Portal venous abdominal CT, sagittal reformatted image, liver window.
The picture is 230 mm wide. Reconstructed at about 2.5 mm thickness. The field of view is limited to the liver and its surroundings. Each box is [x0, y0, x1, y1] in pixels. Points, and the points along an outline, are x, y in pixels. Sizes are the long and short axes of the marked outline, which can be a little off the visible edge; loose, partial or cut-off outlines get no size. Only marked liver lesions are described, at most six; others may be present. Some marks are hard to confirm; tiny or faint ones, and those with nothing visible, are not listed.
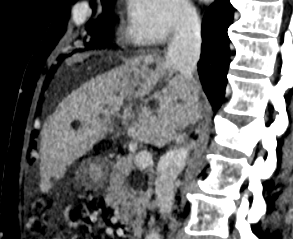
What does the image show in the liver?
This plane shows at least three marked areas, which belong to at least two liver lesions. (1a) Hypoattenuating part, mostly in the left hepatic lobe, at (135, 99). (2) 9 mm hypoattenuating focal lesion in the left lobe, outline 73,120 78,120 80,122 80,126 78,129 75,130 72,128 71,122. (1b) 5 mm hypoattenuating part in the liver, within [150, 64, 155, 69]. Lesion 2 is too small to characterize.
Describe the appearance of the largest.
Part 1a is hypoattenuating to the liver parenchyma by about 20 HU (65 versus 85 HU). It is partially enhancing, ranging from about 30 to 90 HU. It may consist of adjoining lesions.